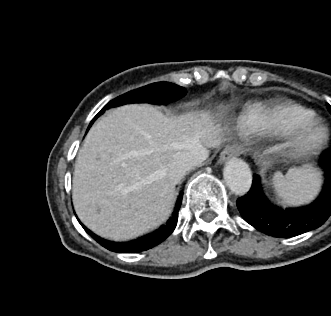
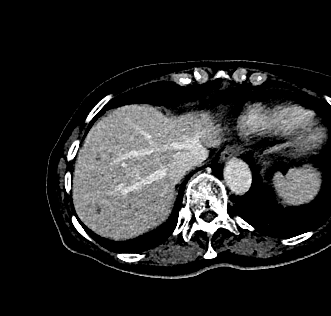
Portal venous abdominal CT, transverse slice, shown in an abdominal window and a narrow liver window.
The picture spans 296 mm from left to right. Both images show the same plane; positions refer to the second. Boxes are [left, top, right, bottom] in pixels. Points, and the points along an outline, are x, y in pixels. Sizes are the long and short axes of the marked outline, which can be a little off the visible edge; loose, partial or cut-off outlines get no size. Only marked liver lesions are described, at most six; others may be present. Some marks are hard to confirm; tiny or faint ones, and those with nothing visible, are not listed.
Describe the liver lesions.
This slice shows a hypoattenuating lesion in the right hepatic lobe, toward the back, about 5 mm. At this size it is too small to characterize.
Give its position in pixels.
It lies within [96, 208, 100, 212].